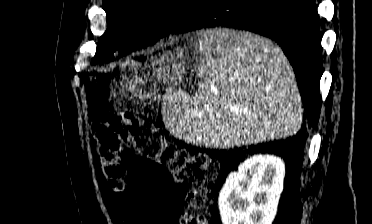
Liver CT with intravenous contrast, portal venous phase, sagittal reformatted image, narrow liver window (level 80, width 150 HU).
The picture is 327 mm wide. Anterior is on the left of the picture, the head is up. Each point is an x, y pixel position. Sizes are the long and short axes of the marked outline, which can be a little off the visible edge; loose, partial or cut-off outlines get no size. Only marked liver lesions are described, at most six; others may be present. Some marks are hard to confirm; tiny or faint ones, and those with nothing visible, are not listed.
This plane shows a large poorly enhancing, hypoattenuating mass in the right liver lobe. It measures about 50 HU against about 85 HU in the liver around it. Position: (174, 66).